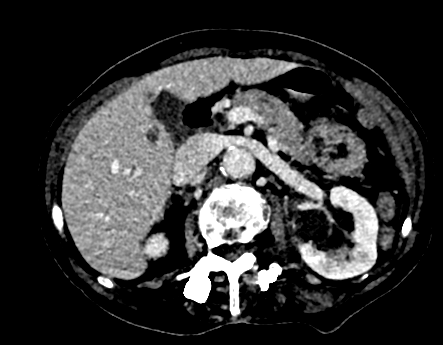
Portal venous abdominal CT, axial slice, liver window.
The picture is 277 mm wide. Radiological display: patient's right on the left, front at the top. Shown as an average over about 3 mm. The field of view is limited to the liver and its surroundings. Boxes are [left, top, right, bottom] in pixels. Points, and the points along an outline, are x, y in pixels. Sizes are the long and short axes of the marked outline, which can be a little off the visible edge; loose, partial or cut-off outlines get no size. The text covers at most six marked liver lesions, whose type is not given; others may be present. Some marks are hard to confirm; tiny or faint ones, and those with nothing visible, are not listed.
Two focal liver lesions are marked on this slice. (1) Poorly enhancing, hypoattenuating focal lesion, 10 x 8 mm, in the liver, outline 154,127 158,128 159,133 157,139 154,142 151,142 148,140 146,134. (2) Hypoattenuating lesion, 3 mm, in the liver, within [148, 93, 151, 96]. Lesion 2 is too small to characterize. Lesion 1 measures about 55 HU against about 105 HU in the liver around it.